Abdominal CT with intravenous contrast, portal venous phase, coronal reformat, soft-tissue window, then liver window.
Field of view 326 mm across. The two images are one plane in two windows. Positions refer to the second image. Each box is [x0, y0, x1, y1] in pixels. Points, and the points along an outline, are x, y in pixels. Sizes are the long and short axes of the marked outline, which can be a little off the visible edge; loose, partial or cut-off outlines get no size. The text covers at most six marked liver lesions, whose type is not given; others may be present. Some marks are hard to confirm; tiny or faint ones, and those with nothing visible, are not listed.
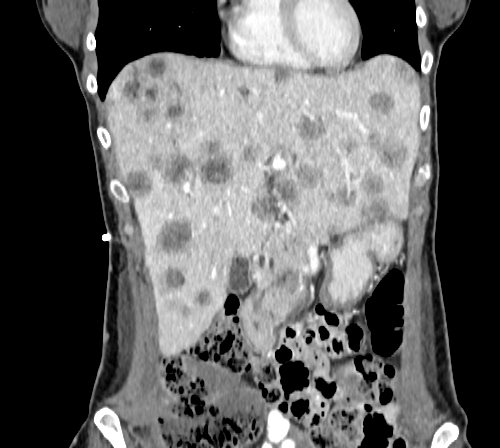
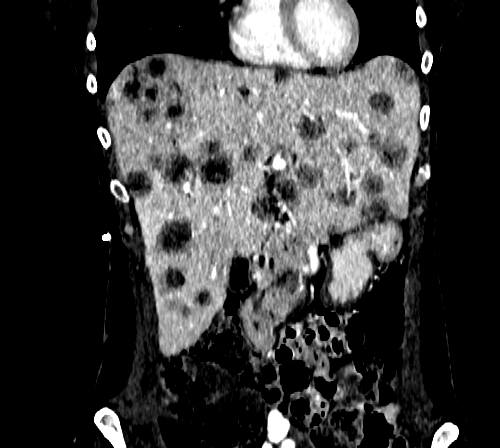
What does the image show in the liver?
There are at least 21 marked areas on this plane; they are parts of at least 12 liver lesions. (1) Hypoattenuating lesion, mostly in the right hepatic lobe, subcapsular, at (150, 83). (2a) Lobulated hypoattenuating part, 56 by 29 mm overall, in the liver, within [149, 140, 233, 185]. (2b) Lobulated hypoattenuating part in the liver, at (295, 175). (3a) Hypoattenuating part in the left liver lobe, 35 by 20 mm overall, within [356, 172, 388, 224]. (4a) Oval hypoattenuating, poorly enhancing part, 28 by 21 mm, in the right liver lobe, within [156, 221, 192, 252]. (3b) 30 by 19 mm hypoattenuating part in the left hepatic lobe, within [366, 131, 406, 167].
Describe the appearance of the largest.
Lesion 1 measures about 90 HU against about 135 HU in the liver around it. It is partially enhancing, ranging from about 25 to 125 HU.